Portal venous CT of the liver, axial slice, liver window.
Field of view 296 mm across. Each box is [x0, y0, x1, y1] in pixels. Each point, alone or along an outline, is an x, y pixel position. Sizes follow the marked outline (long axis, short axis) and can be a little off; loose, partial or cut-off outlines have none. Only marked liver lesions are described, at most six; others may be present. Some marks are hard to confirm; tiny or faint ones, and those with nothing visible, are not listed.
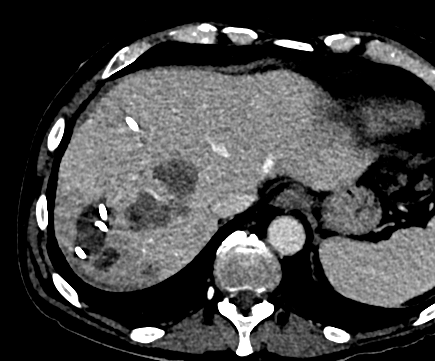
One marked liver lesion appears as three separate parts on this slice. (1a) Lobulated hypoattenuating part mainly in the right lobe, 61 x 37 mm overall, within [124, 159, 197, 231]. (1b) Hypoattenuating part in the right hepatic lobe, posteriorly, at (103, 253). (1c) Hypoattenuating part, in the right hepatic lobe, toward the back, at (149, 274). Part 1a measures about 65 HU against about 110 HU in the liver around it. It could be a cluster of lesions or two adjacent lesions that have merged.